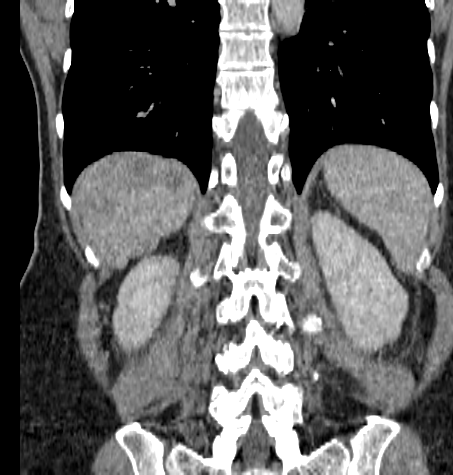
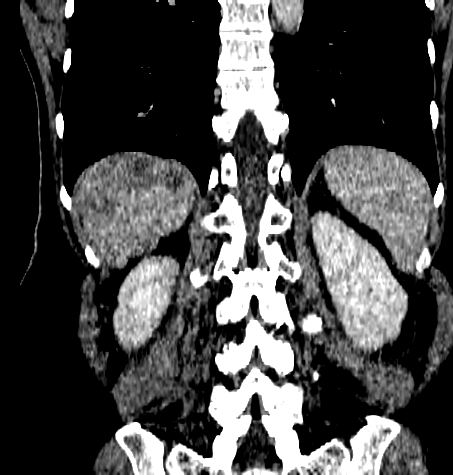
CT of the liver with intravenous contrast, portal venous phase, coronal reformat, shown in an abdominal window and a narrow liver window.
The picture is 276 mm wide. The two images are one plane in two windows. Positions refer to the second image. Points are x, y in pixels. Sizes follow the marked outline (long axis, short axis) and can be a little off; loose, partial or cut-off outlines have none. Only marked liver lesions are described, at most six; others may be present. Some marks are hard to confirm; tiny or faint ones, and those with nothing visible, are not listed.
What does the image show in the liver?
Four marked liver lesions are seen on this plane. (1) Hypoattenuating, poorly enhancing lesion in the right hepatic lobe, at (142, 172). (2) Poorly enhancing, hypoattenuating focal lesion, 16 x 14 mm, in the right lobe, at (173, 180). (3) Hypoattenuating lesion in the right hepatic lobe, at (107, 208). (4) Hypoattenuating focal lesion in the right liver lobe, at (147, 245). Only its margin lies in this plane.
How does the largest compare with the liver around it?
Lesion 1's attenuation is about 50 HU; the adjacent liver is about 80 HU.